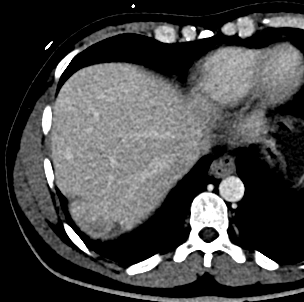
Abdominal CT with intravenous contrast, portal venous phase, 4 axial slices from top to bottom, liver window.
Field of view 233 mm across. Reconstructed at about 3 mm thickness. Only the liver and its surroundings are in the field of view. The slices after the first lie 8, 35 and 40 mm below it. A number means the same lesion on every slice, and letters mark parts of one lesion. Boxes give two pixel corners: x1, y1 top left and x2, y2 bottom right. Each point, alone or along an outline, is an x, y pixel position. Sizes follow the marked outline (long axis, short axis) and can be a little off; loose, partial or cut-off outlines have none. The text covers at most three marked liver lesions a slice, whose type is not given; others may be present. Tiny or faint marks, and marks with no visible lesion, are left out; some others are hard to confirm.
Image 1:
This slice shows two marked areas that join into one lesion outside it. (1a) Hypoattenuating part in the right lobe, posteriorly, at (98, 226). It is larger on the slices below. (1b) Hypoattenuating part, in the right lobe, toward the back, at (115, 228). This slice passes near its upper end. Part 1a's attenuation is about 85 HU; the adjacent liver is about 110 HU.
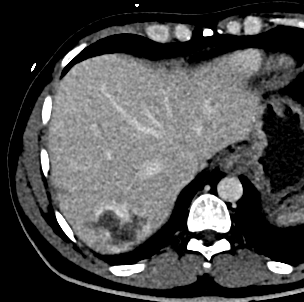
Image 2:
(1) This slice shows a hypoattenuating lesion in the right hepatic lobe, toward the back. It measures about 55 HU against about 115 HU in the liver around it. It is partially enhancing, ranging from about 35 to 85 HU. It lies at (121, 232).
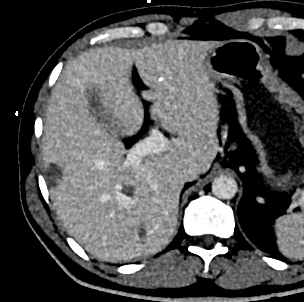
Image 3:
Three marked liver lesions are seen on this slice. (2) Hypoattenuating, poorly enhancing lesion, 1.9 x 1.5 cm, in the right lobe, within x1=44 y1=163 x2=62 y2=187. (3) 1.0 x 0.9 cm rounded hypoattenuating focal lesion in the right liver lobe, within x1=122 y1=185 x2=133 y2=195. (1) Hypoattenuating lesion in the right liver lobe, posteriorly, at (141, 230). It is larger on the slices above. Lesion 2 is hypoattenuating to the liver parenchyma by about 60 HU (55 versus 115 HU). Its margin is well defined.
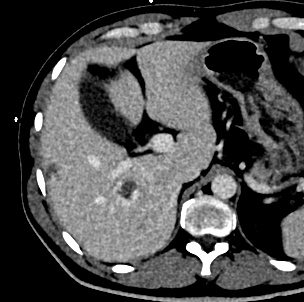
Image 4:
Two focal liver lesions are marked on this slice. (3) Hypoattenuating, poorly enhancing lesion, in the right hepatic lobe, at (126, 190). (2) Round hypoattenuating lesion, 1.2 x 1.0 cm, in the right lobe, within x1=46 y1=164 x2=58 y2=177. Lesion 3 is hypoattenuating to the liver parenchyma by about 65 HU (55 versus 120 HU). It is well defined.
Conclusion: Three liver lesions are marked in the scan in the right lobe.